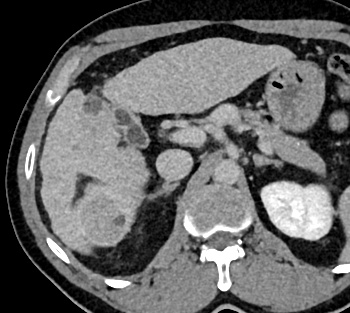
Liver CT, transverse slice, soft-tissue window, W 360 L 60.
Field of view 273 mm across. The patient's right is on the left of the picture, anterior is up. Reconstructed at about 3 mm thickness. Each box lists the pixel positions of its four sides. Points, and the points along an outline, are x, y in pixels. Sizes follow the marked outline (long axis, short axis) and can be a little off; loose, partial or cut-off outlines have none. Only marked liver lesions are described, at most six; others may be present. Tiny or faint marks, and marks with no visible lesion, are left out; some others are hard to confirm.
- Findings: This slice shows two marked liver lesions. (1) 3.7 x 2.9 cm hypoattenuating lesion in the right hepatic lobe, posteriorly, outline (100, 196) (105, 196) (110, 199) (113, 202) (115, 212) (117, 214) (123, 215) (125, 218) (125, 222) (119, 237) (112, 241) (97, 240) (92, 237) (88, 232) (87, 225) (84, 219) (84, 210) (86, 204) (92, 199). (2) 1.6 x 1.5 cm rounded hypoattenuating lesion in the right hepatic lobe, anteriorly, outline (90, 96) (98, 98) (102, 103) (102, 108) (95, 114) (86, 112) (83, 108) (84, 101).
- Appearance: Lesion 1 measures about 95 HU against about 115 HU in the liver around it. It is heterogeneous, ranging from about 40 to 115 HU.
- Impression: Two liver lesions in the right lobe, the largest 3.7 cm on this slice.